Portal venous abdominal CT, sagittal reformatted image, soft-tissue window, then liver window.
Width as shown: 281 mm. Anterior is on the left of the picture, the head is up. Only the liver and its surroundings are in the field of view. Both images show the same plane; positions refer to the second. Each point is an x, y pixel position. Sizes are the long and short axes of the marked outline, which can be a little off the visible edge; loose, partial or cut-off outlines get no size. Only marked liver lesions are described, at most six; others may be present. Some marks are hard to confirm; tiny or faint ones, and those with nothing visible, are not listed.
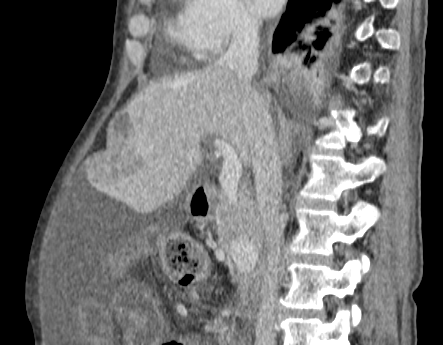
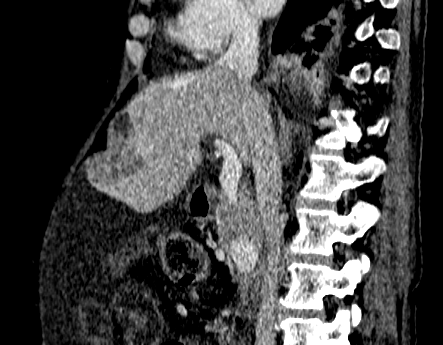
Description: There is a hypoattenuating lesion in the left lobe. It is hypoattenuating to the liver parenchyma by about 30 HU (75 versus 105 HU). It enhances only in part, measuring from about 30 to 100 HU. Its outline is notched, as when neighboring lesions touch. Location on the image: (122, 161).
Impression: Hypoattenuating lesion in the left lobe.